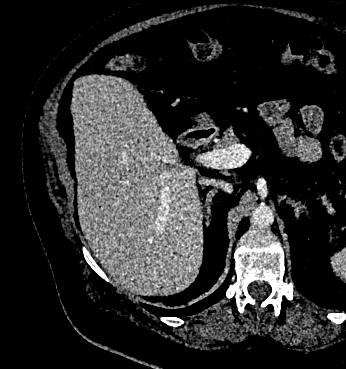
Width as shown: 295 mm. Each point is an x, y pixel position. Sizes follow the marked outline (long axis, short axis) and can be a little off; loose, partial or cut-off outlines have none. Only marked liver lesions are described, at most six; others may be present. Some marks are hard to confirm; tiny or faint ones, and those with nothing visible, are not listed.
CT of the upper abdomen with intravenous contrast, portal venous phase, transverse slice, liver window, W 200 L 80.
- Findings: No liver lesion is outlined on this slice. Liver attenuation is about 90 HU.